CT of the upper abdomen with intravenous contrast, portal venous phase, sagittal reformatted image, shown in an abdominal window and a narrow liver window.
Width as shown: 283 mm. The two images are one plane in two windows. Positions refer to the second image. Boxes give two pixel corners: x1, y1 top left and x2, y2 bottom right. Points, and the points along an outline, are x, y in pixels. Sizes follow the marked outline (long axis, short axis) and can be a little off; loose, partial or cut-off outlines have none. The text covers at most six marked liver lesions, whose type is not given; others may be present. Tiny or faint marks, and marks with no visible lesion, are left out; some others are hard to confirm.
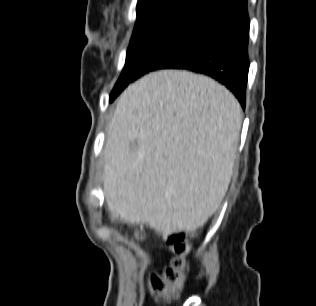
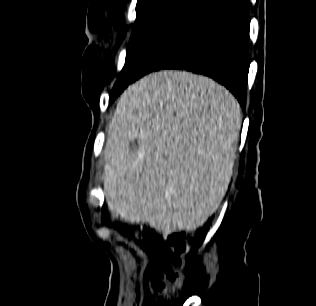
There is a round hypoattenuating lesion in the right lobe, measuring about 11 x 9 mm. It measures about 70 HU against about 105 HU in the liver around it. Outline: 134,139 136,139 138,143 138,147 136,149 130,149 129,143 130,141 133,141.